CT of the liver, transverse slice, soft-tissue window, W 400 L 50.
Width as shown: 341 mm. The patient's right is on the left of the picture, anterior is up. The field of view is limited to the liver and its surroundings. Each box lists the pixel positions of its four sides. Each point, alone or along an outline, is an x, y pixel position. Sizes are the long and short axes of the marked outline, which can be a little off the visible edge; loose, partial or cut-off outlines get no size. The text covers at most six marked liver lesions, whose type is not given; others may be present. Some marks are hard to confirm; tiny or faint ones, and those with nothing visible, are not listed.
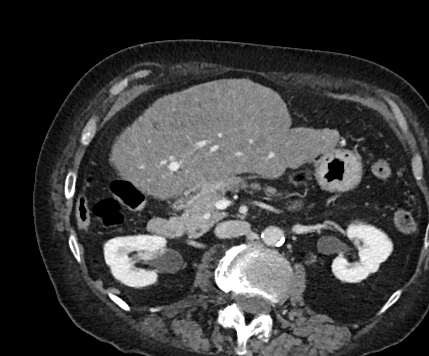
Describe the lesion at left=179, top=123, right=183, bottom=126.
Hypoattenuating focal lesion in the liver, about 0.4 cm. It is too small to characterize.
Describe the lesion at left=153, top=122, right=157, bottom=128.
Hypoattenuating lesion in the liver, about 0.6 x 0.4 cm. At this size it is too small to characterize.